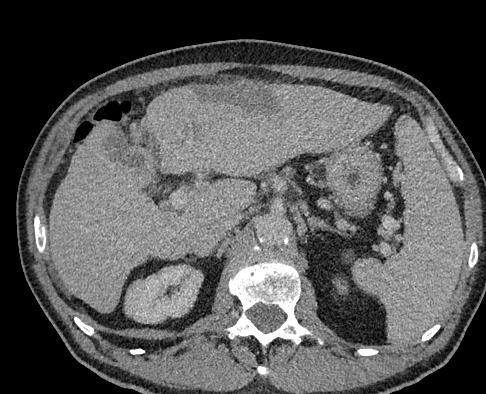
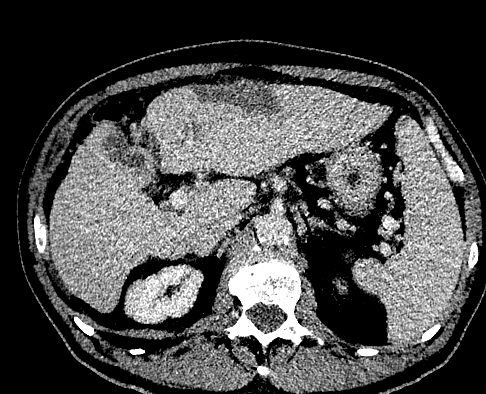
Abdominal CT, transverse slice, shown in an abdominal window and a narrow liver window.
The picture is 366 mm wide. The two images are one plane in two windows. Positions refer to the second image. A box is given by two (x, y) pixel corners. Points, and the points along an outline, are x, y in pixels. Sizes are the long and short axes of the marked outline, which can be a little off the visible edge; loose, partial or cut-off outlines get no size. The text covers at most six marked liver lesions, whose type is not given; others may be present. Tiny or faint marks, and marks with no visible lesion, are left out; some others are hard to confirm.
One marked liver lesion appears as at least two separate parts on this slice. (1a) Large hypoattenuating part, in the left hepatic lobe, at (251, 95). It is larger on the slices above. (1b) Hypoattenuating part in the right lobe, at (116, 147). This slice passes near its lower end. Part 1a is hypoattenuating to the liver parenchyma by about 40 HU (40 versus 80 HU).